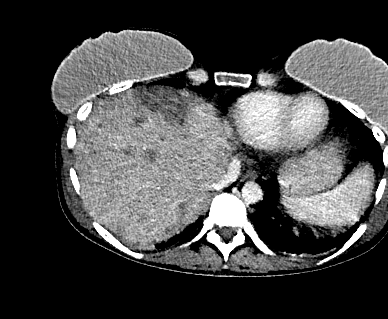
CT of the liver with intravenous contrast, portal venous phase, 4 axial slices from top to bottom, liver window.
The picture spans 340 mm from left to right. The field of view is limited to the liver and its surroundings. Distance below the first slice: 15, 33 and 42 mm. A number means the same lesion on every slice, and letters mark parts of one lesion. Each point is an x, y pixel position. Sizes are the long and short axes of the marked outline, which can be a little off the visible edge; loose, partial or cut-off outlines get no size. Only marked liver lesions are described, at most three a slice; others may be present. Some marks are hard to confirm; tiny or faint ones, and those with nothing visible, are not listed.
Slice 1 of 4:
This slice shows four marked areas, which belong to three liver lesions. (1a) Ovoid hypoattenuating, poorly enhancing part, in the liver, at (169, 105). This slice passes near its upper end. (1b) Hypoattenuating, poorly enhancing part in the right hepatic lobe, at (138, 120). This slice passes near its upper end. (2) Hypoattenuating lesion in the liver, at (183, 206). Part 1a is hypoattenuating to the liver parenchyma by about 30 HU (50 versus 80 HU).
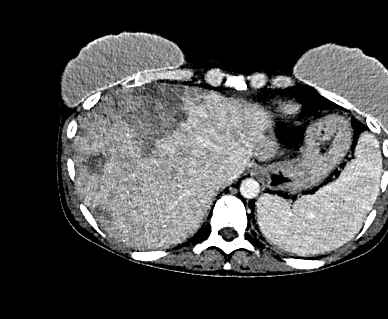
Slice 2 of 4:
This slice shows three marked areas that join into one lesion outside it. (1a) Large lobulated hypoattenuating part in the liver, at (154, 113). (1b) Ovoid hypoattenuating, poorly enhancing part, 24 by 18 mm, in the right liver lobe, at (94, 164). (1c) 13 by 8 mm oval hypoattenuating, poorly enhancing part in the right lobe, at (101, 212). Part 1a's attenuation is about 60 HU; the adjacent liver is about 90 HU. It could be a cluster of lesions or two adjacent lesions that have merged.
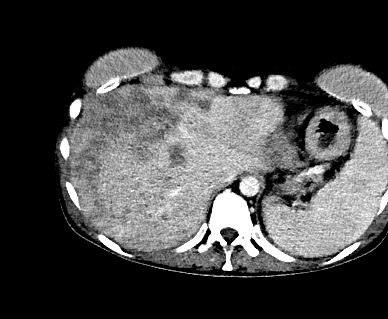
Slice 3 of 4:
This slice shows at least two marked liver lesions. (1) Large hypoattenuating lesion mostly in the right hepatic lobe, at (148, 118). (3) 20 by 16 mm poorly enhancing, hypoattenuating lesion in the liver, at (177, 152). Lesion 1 measures about 65 HU against about 85 HU in the liver around it. It could be a cluster of lesions or two adjacent lesions that have merged.
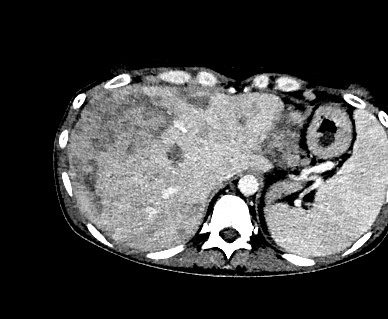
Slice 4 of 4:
This slice shows six marked areas, which belong to four liver lesions. (1a) Large hypoattenuating part, mainly in the right lobe, at (141, 118). (1b) Lobulated hypoattenuating part, in the right hepatic lobe, at (86, 171). (3) 19 by 15 mm poorly enhancing, hypoattenuating focal lesion in the right liver lobe, at (175, 155). Part 1a's attenuation is about 70 HU; the adjacent liver is about 90 HU.
Summary: Six marked liver lesions are seen on these slices in both lobes.